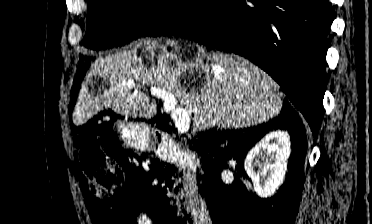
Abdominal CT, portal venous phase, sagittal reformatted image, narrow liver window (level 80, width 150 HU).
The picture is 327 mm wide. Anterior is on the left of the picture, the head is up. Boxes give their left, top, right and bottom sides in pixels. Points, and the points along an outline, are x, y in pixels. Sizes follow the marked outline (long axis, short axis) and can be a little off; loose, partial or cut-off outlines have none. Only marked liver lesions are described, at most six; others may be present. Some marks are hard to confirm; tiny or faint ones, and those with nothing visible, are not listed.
{"findings": "At least two marked liver lesions are seen on this plane. (1) Hypoattenuating lesion, 69 x 36 mm overall, in the liver, abutting the liver capsule, outline (159, 37) (164, 37) (169, 44) (189, 41) (197, 46) (196, 63) (203, 70) (206, 79) (205, 86) (199, 94) (186, 94) (180, 90) (178, 79) (182, 67) (173, 69) (168, 67) (165, 61) (157, 67) (147, 67) (137, 55) (136, 50) (141, 43). (2) Rounded poorly enhancing, hypoattenuating lesion, 22 x 19 mm, in the liver, within left=87, top=74, right=109, bottom=98.", "appearance": "Lesion 1 measures about 50 HU against about 90 HU in the liver around it. It enhances only in part, measuring from about 15 to 90 HU. It could be a cluster of lesions or two adjacent lesions that have merged.", "impression": "Multiple liver lesions, up to 6.9 cm here."}